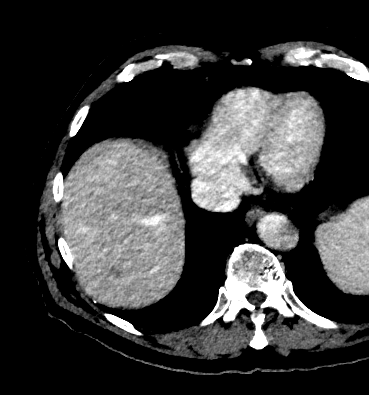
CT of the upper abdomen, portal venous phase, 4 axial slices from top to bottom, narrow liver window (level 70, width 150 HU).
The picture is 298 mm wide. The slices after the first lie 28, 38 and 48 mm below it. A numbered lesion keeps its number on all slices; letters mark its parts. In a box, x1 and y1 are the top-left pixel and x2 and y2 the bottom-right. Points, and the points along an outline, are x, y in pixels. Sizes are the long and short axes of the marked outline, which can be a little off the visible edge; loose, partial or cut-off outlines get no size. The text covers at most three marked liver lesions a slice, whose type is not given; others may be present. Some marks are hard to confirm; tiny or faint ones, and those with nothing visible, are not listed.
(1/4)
(1) There is a hypoattenuating lesion in the right liver lobe, posteriorly, measuring about 0.7 x 0.5 cm. At this size it is too small to characterize. It lies within x1=113 y1=269 x2=120 y2=275.
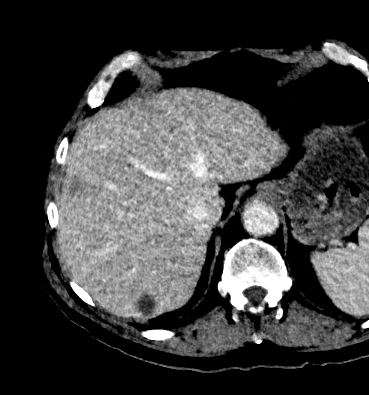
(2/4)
This slice shows two marked liver lesions. (2) 1.8 x 1.6 cm round hypoattenuating focal lesion in the right lobe, posteriorly, within x1=137 y1=294 x2=155 y2=315. (3) Hypoattenuating lesion in the right lobe, at (76, 186). It is larger on the slices below. Lesion 2 is hypoattenuating to the liver parenchyma by about 55 HU (30 versus 85 HU).
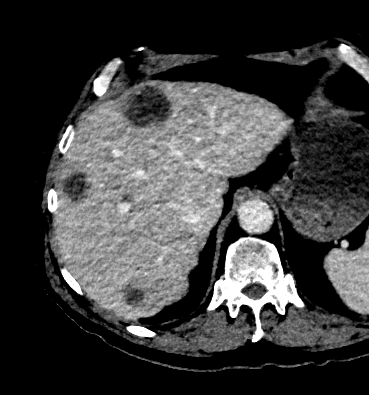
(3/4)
Three focal liver lesions are marked on this slice. (4) 4.1 x 3.4 cm hypoattenuating mass lesion in the liver, within x1=121 y1=86 x2=170 y2=126. (3) Hypoattenuating lesion, 2.5 x 2.3 cm, in the right hepatic lobe, within x1=62 y1=171 x2=90 y2=201. (2) 2.1 x 1.7 cm hypoattenuating, poorly enhancing lesion in the right lobe, toward the back, within x1=124 y1=285 x2=144 y2=306. Lesion 4 measures about 25 HU against about 80 HU in the liver around it.
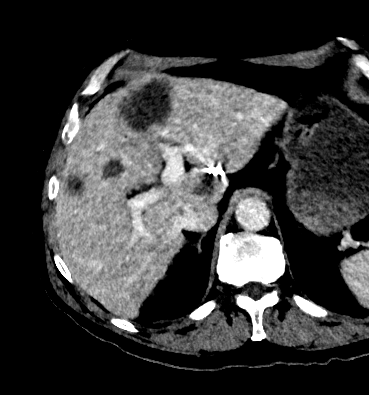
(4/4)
This slice shows three marked liver lesions. (4) Hypoattenuating focal lesion, 4.8 x 4.0 cm, in the liver, within x1=118 y1=79 x2=171 y2=131. (3) Rounded poorly enhancing, hypoattenuating lesion, 1.9 x 1.8 cm, in the right lobe, within x1=65 y1=174 x2=84 y2=195. (5) 1.9 x 1.5 cm hypoattenuating focal lesion in the right lobe, within x1=103 y1=160 x2=123 y2=178. Lesion 4 measures about 20 HU against about 80 HU in the liver around it.
Summary: Five marked liver lesions are seen on these slices. The largest spans 44 mm transverse, 43 mm anteroposterior and 35 mm craniocaudal, volume about 32 mL.